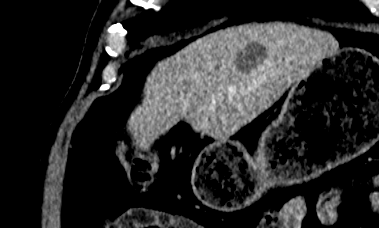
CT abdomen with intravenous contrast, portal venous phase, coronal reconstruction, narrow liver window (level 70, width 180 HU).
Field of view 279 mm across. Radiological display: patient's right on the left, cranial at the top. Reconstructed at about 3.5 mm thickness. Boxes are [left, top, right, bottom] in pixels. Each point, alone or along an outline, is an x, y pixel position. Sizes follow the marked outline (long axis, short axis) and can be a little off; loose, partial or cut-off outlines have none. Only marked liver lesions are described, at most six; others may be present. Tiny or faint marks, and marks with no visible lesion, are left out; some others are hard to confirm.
Findings: There is an oval poorly enhancing, hypoattenuating lesion in the left liver lobe, measuring about 2.6 x 1.9 cm. It measures about 45 HU against about 85 HU in the liver around it. Its outline runs through 249,42 257,42 263,45 265,48 266,56 258,67 249,72 243,72 238,70 235,66 234,58 236,53.
Conclusion: Oval poorly enhancing, hypoattenuating lesion, 2.6 cm, in the left liver lobe.